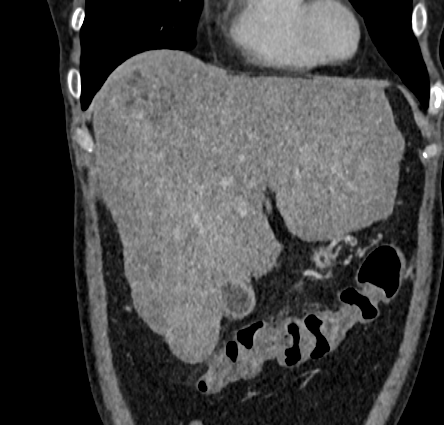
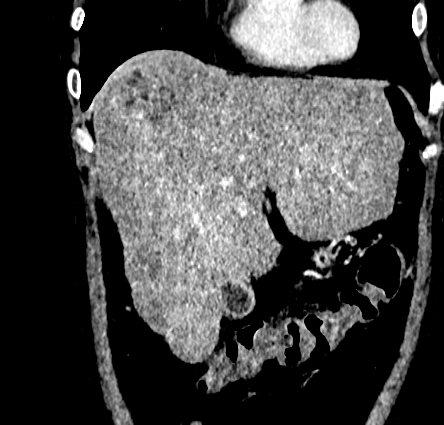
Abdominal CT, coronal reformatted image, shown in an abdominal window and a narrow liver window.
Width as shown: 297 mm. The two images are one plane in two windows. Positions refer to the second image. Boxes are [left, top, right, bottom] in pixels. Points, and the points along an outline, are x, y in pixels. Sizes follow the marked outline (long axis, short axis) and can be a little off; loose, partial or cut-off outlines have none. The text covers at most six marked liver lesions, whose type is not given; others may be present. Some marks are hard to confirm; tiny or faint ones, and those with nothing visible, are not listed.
On this image: At least three marked liver lesions are seen on this plane. (1) Large lobulated heterogeneous lesion, in the liver, at (151, 93). (2) Faintly hypoattenuating lesion, in the liver, at (143, 265). Only its margin lies in this plane. (3) Hypoattenuating focal lesion, in the liver, at (156, 310). Lesion 1 may consist of adjoining lesions.
IMPRESSION: Multiple liver lesions.